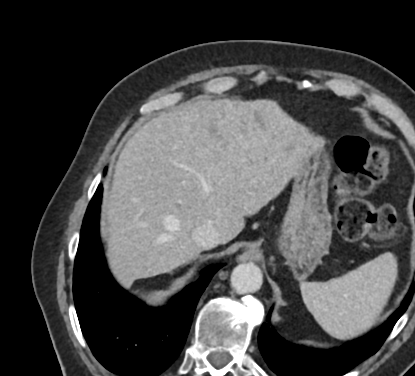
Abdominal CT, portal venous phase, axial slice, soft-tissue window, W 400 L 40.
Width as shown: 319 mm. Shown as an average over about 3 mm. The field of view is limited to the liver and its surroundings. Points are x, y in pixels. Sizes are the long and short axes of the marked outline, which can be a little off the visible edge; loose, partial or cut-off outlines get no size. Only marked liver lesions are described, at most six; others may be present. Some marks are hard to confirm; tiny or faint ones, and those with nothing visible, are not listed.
Findings: One marked liver lesion appears as two separate parts on this slice. (1a) Oval hypoattenuating part in the left lobe, at (257, 114). This slice passes near its upper end. (1b) Oval hypoattenuating part, in the left liver lobe, at (212, 128). It is larger on the slices below. Part 1a measures about 65 HU against about 100 HU in the liver around it.